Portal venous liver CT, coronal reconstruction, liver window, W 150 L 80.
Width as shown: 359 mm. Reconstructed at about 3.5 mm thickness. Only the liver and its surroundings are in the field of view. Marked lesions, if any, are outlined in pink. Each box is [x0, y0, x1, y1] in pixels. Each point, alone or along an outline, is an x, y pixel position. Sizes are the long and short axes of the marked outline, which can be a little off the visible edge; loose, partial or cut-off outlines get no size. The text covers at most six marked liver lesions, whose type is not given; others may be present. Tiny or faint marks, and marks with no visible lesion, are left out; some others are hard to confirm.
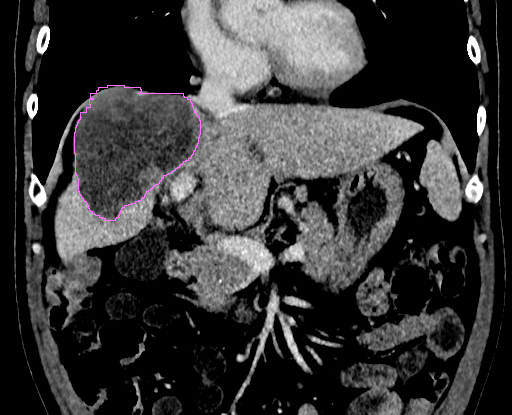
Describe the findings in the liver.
Poorly enhancing, hypoattenuating mass mainly in the right lobe, subcapsular, about 10.4 x 8.0 cm.
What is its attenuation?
Its attenuation is about 45 HU; the adjacent liver is about 90 HU.